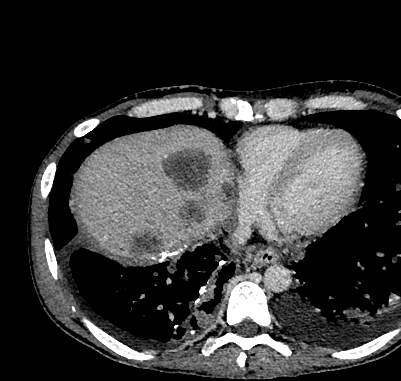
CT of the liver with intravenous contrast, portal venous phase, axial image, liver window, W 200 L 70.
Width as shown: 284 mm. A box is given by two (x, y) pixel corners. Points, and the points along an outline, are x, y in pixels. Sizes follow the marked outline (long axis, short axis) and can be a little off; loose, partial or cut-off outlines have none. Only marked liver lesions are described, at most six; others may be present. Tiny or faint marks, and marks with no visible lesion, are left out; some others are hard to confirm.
This slice shows four marked areas that join into one lesion outside it. (1a) Hypoattenuating, poorly enhancing part in the liver, at (189, 169). This slice passes near its upper end. (1b) Oval poorly enhancing, hypoattenuating part, in the right liver lobe, toward the back, at (146, 242). This slice passes near its upper end. (1c) Rounded poorly enhancing, hypoattenuating part in the liver, at (192, 211). It is larger on the slices below. (1d) Poorly enhancing, hypoattenuating part, in the liver, at (230, 192). This slice passes near its upper end. Part 1a's attenuation is about 35 HU; the adjacent liver is about 85 HU.